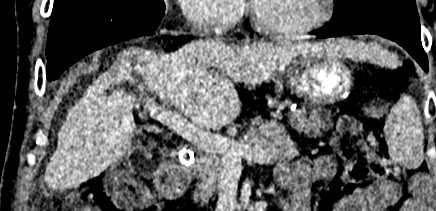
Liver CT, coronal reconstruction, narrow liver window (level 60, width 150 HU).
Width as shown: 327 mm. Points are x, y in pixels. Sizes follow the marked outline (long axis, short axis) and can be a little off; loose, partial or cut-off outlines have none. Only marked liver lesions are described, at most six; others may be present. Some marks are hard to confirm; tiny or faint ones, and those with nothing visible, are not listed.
There is a lesion in the right liver lobe. Location on the image: (124, 79).